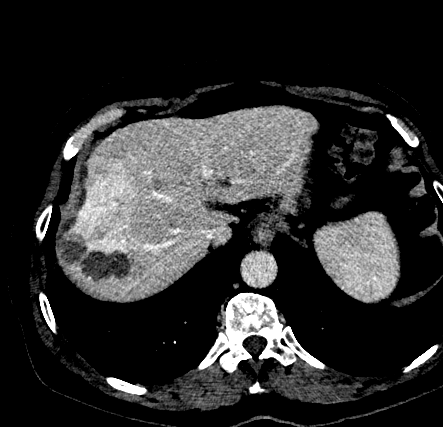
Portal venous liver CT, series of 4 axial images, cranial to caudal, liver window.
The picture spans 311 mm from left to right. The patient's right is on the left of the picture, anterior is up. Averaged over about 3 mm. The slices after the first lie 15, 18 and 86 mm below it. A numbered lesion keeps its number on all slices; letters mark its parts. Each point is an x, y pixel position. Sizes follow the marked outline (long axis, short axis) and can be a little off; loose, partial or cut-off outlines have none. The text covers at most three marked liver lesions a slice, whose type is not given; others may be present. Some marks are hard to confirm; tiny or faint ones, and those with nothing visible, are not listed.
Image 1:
(1) There is a lobulated hypoattenuating, poorly enhancing lesion in the right lobe, measuring about 5.4 x 2.1 cm overall. It is hypoattenuating to the liver parenchyma by about 65 HU (55 versus 120 HU). It may consist of adjoining lesions.
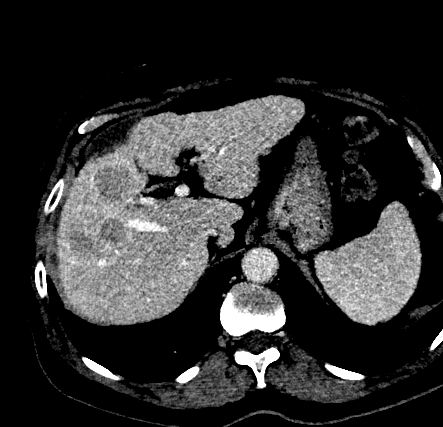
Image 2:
This slice shows at least two marked liver lesions. (2) Hypoattenuating focal lesion, 2.6 x 2.5 cm, in the right hepatic lobe, at (113, 183). (3) Hypoattenuating lesion, 1.7 x 1.6 cm, in the right lobe, at (112, 230). Lesion 2's attenuation is about 100 HU; the adjacent liver is about 125 HU.
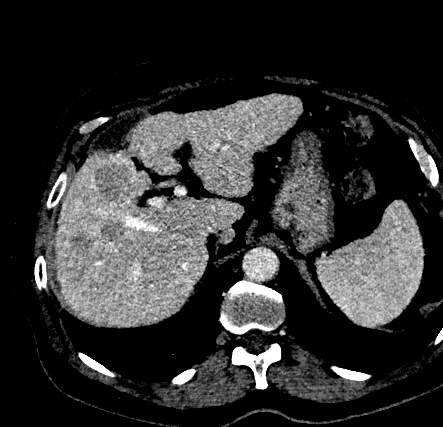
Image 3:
This slice shows two marked liver lesions. (2) Round hypoattenuating lesion, 2.7 x 2.6 cm, in the right hepatic lobe, at (113, 181). (3) Hypoattenuating lesion, 1.6 x 1.3 cm, in the right liver lobe, at (111, 230). Lesion 2 is hypoattenuating to the liver parenchyma by about 20 HU (100 versus 120 HU).
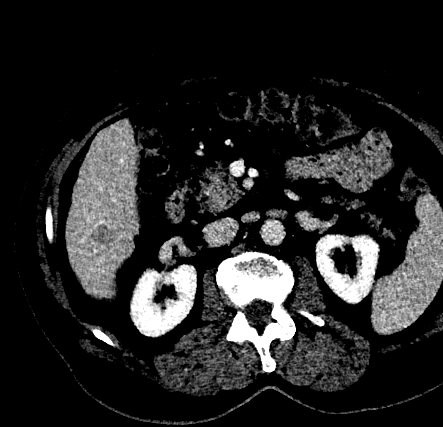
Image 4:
(4) A round hypoattenuating lesion is seen in the right liver lobe; it measures about 1.3 x 1.1 cm on this slice. It measures about 90 HU against about 115 HU in the liver around it. Position: (103, 233).
Conclusion: Four marked liver lesions are seen on these slices in the right lobe. The largest is 5.2 x 3.2 x 3.0 cm in extent (transverse x anteroposterior x craniocaudal), about 15 mL.